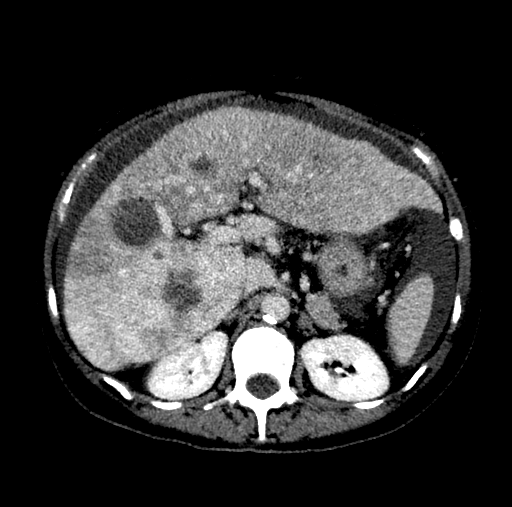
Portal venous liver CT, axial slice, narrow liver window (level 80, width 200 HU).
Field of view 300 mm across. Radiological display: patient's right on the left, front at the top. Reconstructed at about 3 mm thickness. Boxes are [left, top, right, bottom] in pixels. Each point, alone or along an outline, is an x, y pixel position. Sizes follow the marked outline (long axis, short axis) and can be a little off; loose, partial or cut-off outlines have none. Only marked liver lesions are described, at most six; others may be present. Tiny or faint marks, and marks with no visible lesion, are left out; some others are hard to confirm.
There are six marked areas on this slice; they are parts of five liver lesions. (1) Hypoattenuating lesion, 33 x 29 mm, mainly in the right lobe, within [107, 198, 161, 248]. (2a) 34 x 25 mm hypoattenuating, poorly enhancing part mainly in the right lobe, within [161, 270, 202, 327]. (3) Hypoattenuating lesion in the right hepatic lobe, at (83, 262). It is larger on the slices above. (2b) Hypoattenuating part, in the right liver lobe, at (161, 338). (4) Ovoid hypoattenuating focal lesion in the liver, at (203, 166). It is larger on the slices above. (5) Hypoattenuating focal lesion, in the right lobe, at (158, 255). Lesion 1's attenuation is about 40 HU; the adjacent liver is about 95 HU. Its margin is well defined.